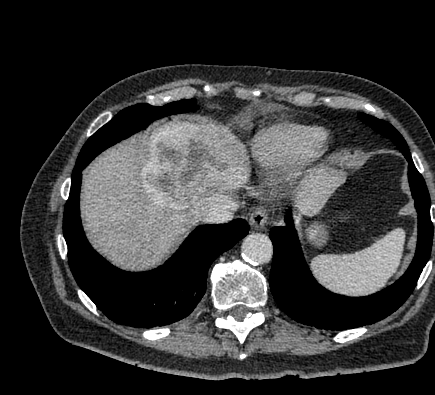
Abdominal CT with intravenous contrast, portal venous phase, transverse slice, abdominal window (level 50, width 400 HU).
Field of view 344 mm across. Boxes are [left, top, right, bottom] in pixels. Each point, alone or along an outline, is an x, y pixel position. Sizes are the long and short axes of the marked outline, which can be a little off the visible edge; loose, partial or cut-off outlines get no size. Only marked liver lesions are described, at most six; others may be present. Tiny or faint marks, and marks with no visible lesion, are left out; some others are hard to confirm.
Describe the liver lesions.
There is a heterogeneously enhancing mass lesion in the liver, subcapsular, measuring about 8.5 x 6.4 cm.
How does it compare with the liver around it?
It enhances only in part, measuring from about 30 to 135 HU.
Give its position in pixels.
Location on the image: [144, 124, 248, 203].